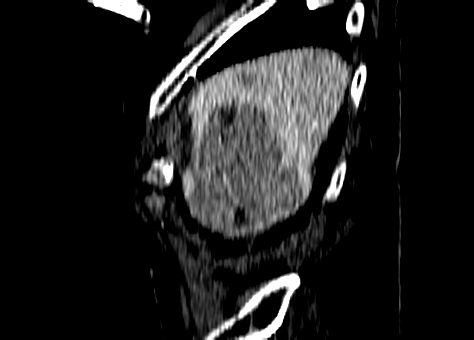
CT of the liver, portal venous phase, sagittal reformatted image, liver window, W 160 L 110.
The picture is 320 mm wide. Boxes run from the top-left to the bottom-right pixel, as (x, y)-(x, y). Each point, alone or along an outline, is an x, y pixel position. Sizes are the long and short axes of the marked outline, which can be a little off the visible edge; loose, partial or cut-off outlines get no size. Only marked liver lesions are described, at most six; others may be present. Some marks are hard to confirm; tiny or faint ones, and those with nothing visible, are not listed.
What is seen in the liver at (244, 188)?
Large lobulated hypoattenuating mass in the right hepatic lobe, abutting the liver capsule. It measures about 90 HU against about 130 HU in the liver around it. It may consist of adjoining lesions.
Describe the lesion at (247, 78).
Round hypoattenuating focal lesion in the right liver lobe, about 1.4 x 1.2 cm. It is hypoattenuating to the liver parenchyma by about 30 HU (95 versus 125 HU).